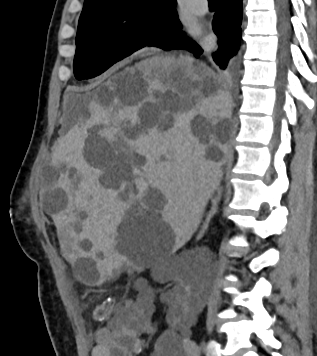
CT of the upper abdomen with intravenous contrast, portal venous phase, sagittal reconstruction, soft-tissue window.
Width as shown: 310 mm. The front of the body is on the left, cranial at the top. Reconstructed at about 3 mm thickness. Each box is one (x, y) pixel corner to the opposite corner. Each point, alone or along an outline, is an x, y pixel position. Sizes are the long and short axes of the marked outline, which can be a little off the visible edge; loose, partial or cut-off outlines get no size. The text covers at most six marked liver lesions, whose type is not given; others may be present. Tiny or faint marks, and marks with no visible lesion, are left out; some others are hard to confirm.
On this image: One marked liver lesion appears as seven separate parts on this plane. (1a) Large hypoattenuating part mostly in the left hepatic lobe, at (143, 235). (1b) Large hypoattenuating part in the liver, at (184, 84). (1c) Hypoattenuating part, 5.1 x 3.6 cm overall, in the liver, within (191, 115) to (233, 162). (1d) Hypoattenuating part in the left lobe, at (55, 200). (1e) Hypoattenuating part in the left liver lobe, 5.1 x 3.2 cm overall, within (98, 69) to (146, 110). (1f) Hypoattenuating part, in the left lobe, at (74, 228). Part 1a is hypoattenuating to the liver parenchyma by about 65 HU (10 versus 75 HU). Its outline is notched, as when neighboring lesions touch. It is well defined.